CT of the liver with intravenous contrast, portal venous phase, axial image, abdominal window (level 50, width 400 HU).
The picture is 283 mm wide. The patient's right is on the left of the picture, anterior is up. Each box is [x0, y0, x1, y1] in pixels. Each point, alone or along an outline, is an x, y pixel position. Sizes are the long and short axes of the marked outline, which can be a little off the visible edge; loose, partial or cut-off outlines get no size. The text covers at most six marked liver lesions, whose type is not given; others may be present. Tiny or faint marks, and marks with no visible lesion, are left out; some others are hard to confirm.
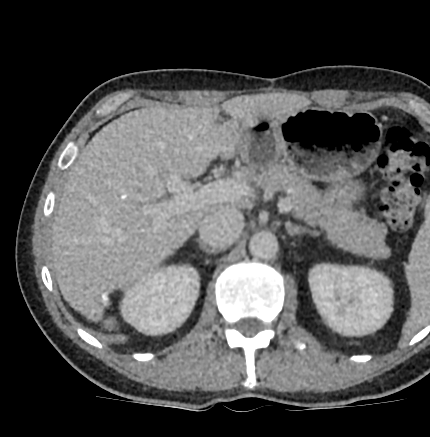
- Findings: Hyperattenuating lesion in the right liver lobe. It is larger on the slices above.
- Position: (105, 301).
- Impression: Hyperattenuating lesion in the right liver lobe on this slice.